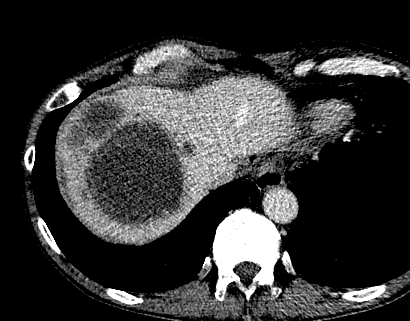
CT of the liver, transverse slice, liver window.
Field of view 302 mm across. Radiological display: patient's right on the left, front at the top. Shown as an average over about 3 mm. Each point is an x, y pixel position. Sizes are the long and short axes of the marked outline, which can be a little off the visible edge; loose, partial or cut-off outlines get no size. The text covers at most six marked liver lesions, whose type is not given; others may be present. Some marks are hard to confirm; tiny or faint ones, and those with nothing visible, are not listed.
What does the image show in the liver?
This slice shows a lobulated hypoattenuating mass lesion mostly in the right hepatic lobe, about 10.4 x 8.2 cm overall.
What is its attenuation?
It measures about 30 HU against about 85 HU in the liver around it. Its outline is notched, as when neighboring lesions touch.